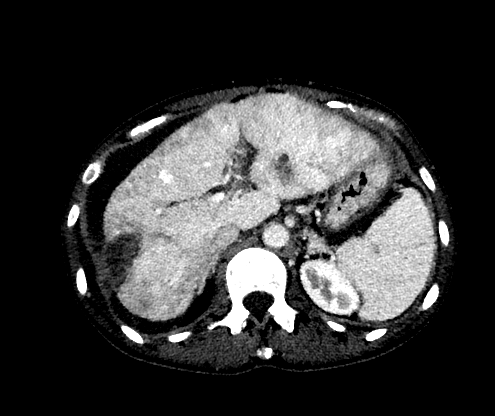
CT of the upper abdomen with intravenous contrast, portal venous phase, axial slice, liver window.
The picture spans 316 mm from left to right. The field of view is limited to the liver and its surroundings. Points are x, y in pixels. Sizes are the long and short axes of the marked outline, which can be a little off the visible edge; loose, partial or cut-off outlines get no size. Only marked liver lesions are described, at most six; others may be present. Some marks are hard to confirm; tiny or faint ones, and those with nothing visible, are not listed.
{"findings": "This slice shows two marked liver lesions. (1) Ovoid hypoattenuating lesion, 40 by 23 mm, in the right hepatic lobe, at (119, 253). (2) 20 by 13 mm oval hypoattenuating focal lesion in the liver, at (282, 167).", "appearance": "Lesion 1 measures about 65 HU against about 150 HU in the liver around it.", "impression": "Two liver lesions, the largest 4.0 cm on this slice."}